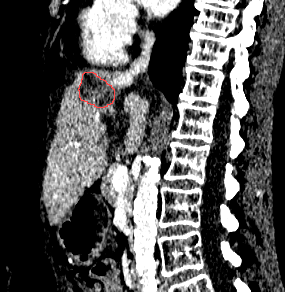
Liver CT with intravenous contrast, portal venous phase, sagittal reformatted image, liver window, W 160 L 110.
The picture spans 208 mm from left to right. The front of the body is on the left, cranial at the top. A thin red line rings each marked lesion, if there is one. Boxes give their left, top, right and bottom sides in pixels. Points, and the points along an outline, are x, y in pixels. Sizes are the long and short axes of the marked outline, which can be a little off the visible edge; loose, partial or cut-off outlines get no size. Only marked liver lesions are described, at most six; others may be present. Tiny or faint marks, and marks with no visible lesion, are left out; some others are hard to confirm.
This plane shows a hypoattenuating lesion mainly in the left lobe, about 29 by 20 mm. It measures about 70 HU against about 120 HU in the liver around it. It is partially enhancing, ranging from about 35 to 105 HU.